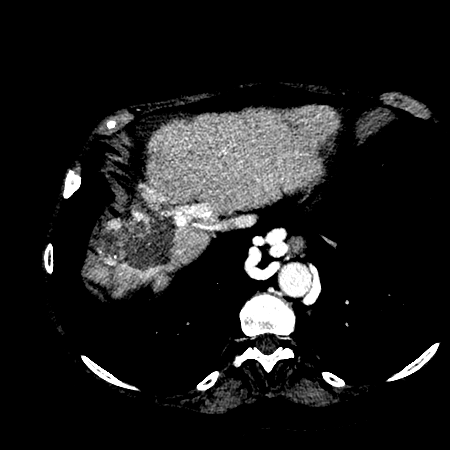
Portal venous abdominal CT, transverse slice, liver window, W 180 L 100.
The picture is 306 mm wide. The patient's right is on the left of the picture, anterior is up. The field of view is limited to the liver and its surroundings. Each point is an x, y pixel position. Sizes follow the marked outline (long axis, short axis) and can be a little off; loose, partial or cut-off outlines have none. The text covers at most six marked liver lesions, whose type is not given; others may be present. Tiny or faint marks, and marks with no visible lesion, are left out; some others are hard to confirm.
Description: A poorly enhancing, hypoattenuating mass is seen in the right liver lobe; it measures about 44 by 35 mm on this slice. It is hypoattenuating to the liver parenchyma by about 55 HU (60 versus 115 HU). It is well circumscribed.
IMPRESSION: Poorly enhancing, hypoattenuating mass, 4.4 cm, in the right liver lobe.